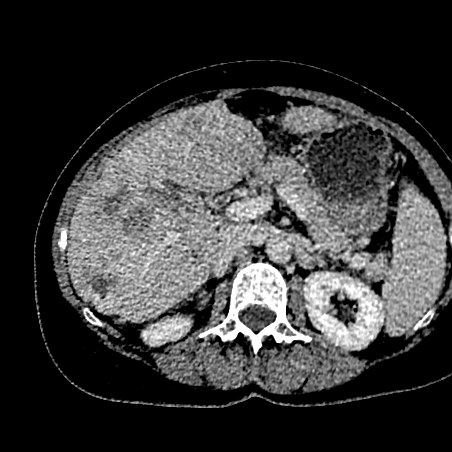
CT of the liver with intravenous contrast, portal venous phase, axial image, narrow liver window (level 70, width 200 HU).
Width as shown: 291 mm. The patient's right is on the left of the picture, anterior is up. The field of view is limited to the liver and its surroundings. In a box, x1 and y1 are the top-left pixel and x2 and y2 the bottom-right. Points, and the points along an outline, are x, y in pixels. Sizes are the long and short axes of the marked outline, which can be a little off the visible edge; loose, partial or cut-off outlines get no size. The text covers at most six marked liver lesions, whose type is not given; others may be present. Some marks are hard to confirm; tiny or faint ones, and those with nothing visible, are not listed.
{"findings": "Three focal liver lesions are marked on this slice. (1) Lobulated hypoattenuating mass lesion in the right lobe, at (139, 219). It is larger on the slices above. (2) Oval hypoattenuating, poorly enhancing lesion in the right hepatic lobe, at (102, 286). (3) Hypoattenuating lesion in the liver, at (197, 256). It is larger on the slices below.", "appearance": "Lesion 1 measures about 65 HU against about 90 HU in the liver around it. It enhances only in part, measuring from about 30 to 95 HU. It may consist of adjoining lesions.", "impression": "Three liver lesions on this slice. All are hypoattenuating to the liver."}